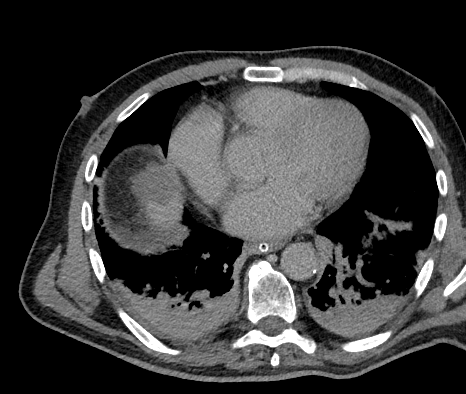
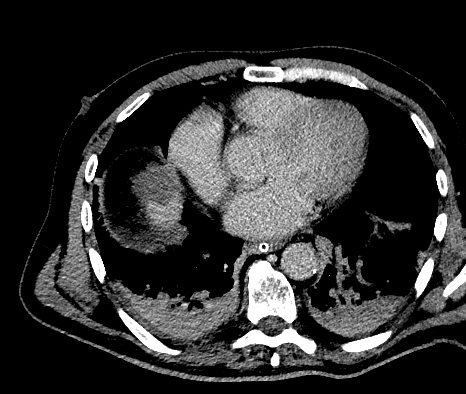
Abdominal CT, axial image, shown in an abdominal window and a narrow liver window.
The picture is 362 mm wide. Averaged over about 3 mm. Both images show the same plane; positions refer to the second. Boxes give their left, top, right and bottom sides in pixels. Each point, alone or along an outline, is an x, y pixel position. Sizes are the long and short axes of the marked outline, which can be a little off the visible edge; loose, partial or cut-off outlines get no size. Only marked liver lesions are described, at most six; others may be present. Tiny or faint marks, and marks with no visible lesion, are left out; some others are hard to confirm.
There is a round hypoattenuating lesion in the right liver lobe. It is larger on the slices below. Its attenuation is about 40 HU; the adjacent liver is about 65 HU. Location on the image: (158, 185).